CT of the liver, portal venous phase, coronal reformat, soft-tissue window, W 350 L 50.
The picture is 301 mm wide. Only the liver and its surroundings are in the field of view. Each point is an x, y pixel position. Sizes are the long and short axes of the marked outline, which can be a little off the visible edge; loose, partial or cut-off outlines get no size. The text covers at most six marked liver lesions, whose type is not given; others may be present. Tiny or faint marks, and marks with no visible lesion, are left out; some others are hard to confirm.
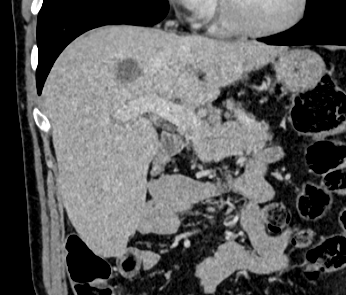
There is a rounded hypoattenuating lesion mostly in the right hepatic lobe, measuring about 22 by 20 mm. It is hypoattenuating to the liver parenchyma by about 75 HU (30 versus 105 HU).